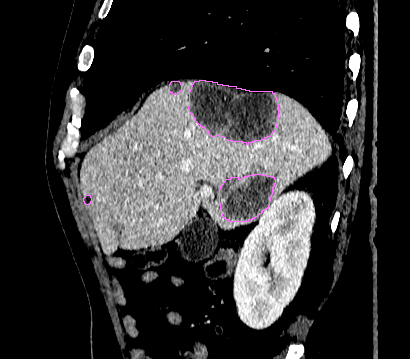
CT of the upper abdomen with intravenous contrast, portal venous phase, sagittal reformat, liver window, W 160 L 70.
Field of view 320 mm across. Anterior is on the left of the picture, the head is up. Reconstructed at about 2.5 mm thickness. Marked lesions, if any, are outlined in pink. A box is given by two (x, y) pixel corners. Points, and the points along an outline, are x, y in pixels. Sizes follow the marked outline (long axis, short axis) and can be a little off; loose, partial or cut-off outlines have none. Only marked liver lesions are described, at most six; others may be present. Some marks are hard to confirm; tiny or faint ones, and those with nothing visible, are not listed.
Description: There are four marked areas on this plane; they are parts of three liver lesions. (1a) 7.2 x 4.4 cm ovoid hypoattenuating part in the right lobe, at (239, 115). (1b) 4.9 x 3.6 cm oval poorly enhancing, hypoattenuating part in the right hepatic lobe, at (241, 200). (2) Round hypoattenuating lesion, 1.0 x 0.9 cm, in the right hepatic lobe, subcapsular, at (175, 87). (3) Hypoattenuating lesion, 0.6 cm, in the liver, at (87, 200). Lesion 3 is too small to characterize. Part 1a is hypoattenuating to the liver parenchyma by about 70 HU (30 versus 100 HU). It is well circumscribed.
Summary: Multiple liver lesions, up to 7.2 cm here. All are hypoattenuating to the liver.